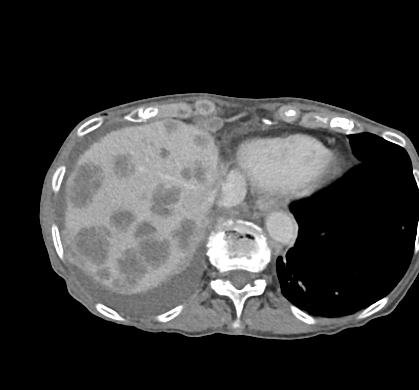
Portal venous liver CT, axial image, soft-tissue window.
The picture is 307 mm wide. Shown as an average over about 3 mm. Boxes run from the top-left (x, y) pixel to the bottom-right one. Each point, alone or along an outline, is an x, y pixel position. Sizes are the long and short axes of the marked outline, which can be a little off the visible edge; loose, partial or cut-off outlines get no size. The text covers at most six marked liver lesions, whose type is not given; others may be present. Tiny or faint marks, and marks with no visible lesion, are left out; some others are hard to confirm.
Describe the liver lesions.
This slice shows eight marked areas, which belong to four liver lesions. (1a) Large poorly enhancing, hypoattenuating part in the right lobe, at (90, 246). (1b) 36 by 24 mm oval hypoattenuating, poorly enhancing part in the right hepatic lobe, within (68, 161) to (105, 207). (1c) 26 by 21 mm poorly enhancing, hypoattenuating part in the right liver lobe, within (150, 185) to (179, 216). (2a) Hypoattenuating part, in the liver, at (196, 171). (1d) Round poorly enhancing, hypoattenuating part, 18 by 18 mm, in the right lobe, within (112, 154) to (135, 177). (2b) Hypoattenuating part, 11 by 8 mm, in the liver, within (194, 135) to (208, 146).
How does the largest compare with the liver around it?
Part 1a's attenuation is about 45 HU; the adjacent liver is about 100 HU. It could be a cluster of lesions or two adjacent lesions that have merged.